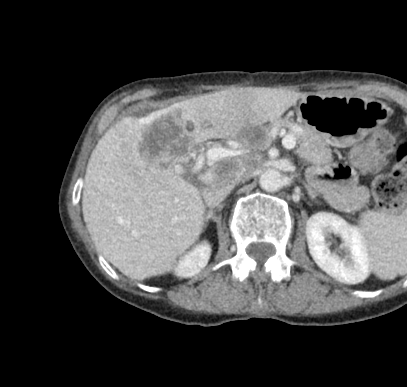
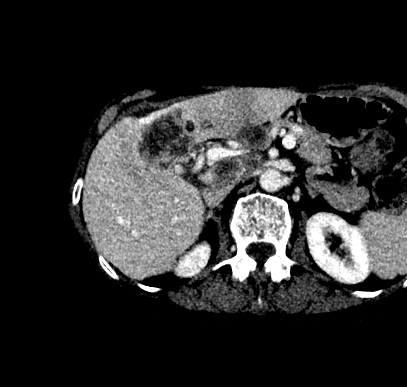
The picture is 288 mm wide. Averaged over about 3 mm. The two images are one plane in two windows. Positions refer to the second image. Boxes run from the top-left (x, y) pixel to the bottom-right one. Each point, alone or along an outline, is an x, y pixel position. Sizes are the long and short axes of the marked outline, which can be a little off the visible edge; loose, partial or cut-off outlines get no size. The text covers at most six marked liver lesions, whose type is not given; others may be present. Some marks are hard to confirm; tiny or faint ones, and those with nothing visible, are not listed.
Abdominal CT, portal venous phase, axial slice, soft-tissue window, then liver window.
FINDINGS: This slice shows two marked liver lesions. (1) Hypoattenuating lesion, 42 x 36 mm, mainly in the right lobe, outline 175,110 180,112 181,121 191,136 193,142 190,149 183,157 168,163 165,167 162,167 158,161 150,162 141,155 139,152 139,143 142,140 144,129 148,125 162,115. (2) Hypoattenuating lesion in the liver, at (248, 131). Lesion 1 is hypoattenuating to the liver parenchyma by about 75 HU (55 versus 130 HU). It is partially enhancing, ranging from about 30 to 100 HU.
Impression: Multiple liver lesions, up to 4.2 cm here.